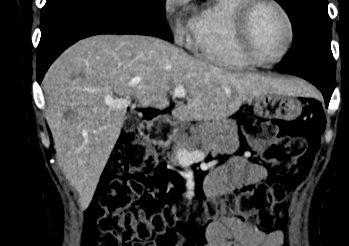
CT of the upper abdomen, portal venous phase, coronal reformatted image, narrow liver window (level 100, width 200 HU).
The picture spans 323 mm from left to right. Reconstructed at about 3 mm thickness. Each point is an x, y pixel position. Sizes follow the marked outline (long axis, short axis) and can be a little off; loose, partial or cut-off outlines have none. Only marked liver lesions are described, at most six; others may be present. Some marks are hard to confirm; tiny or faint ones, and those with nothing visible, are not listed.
Description: This plane shows two marked liver lesions. (1) Rounded hypoattenuating lesion, 12 x 11 mm, in the right hepatic lobe, at (69, 114). (2) Hypoattenuating lesion in the right hepatic lobe, at (81, 76). Lesion 1 is hypoattenuating to the liver parenchyma by about 30 HU (80 versus 110 HU).
IMPRESSION: Multiple liver lesions in the right lobe, up to 1.2 cm here.